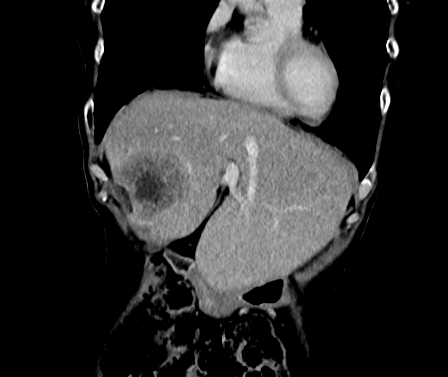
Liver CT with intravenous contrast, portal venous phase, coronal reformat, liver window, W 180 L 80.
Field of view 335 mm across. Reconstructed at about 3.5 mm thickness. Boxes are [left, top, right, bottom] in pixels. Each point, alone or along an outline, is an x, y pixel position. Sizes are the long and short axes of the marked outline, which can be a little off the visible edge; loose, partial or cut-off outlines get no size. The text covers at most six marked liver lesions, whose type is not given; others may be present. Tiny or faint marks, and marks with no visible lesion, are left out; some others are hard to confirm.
{"findings": "This plane shows a rounded hypoattenuating lesion in the liver, about 54 by 51 mm.", "appearance": "It measures about 60 HU against about 85 HU in the liver around it. It is partially enhancing, ranging from about 25 to 80 HU.", "position": "Its edge follows 141,152 161,152 162,154 170,154 176,156 187,175 187,189 184,197 150,218 144,218 140,216 137,210 136,203 133,200 130,191 118,174 120,168 130,156 140,154.", "impression": "Rounded hypoattenuating lesion in the liver, 5.4 cm on this plane."}